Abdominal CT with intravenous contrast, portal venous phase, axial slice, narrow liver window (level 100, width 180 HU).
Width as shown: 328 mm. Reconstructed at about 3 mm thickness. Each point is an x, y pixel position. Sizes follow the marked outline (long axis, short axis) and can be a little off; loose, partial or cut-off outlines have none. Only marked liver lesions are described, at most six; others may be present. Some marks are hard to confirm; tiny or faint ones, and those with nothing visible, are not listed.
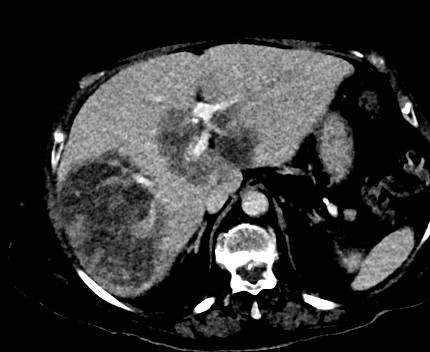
One marked liver lesion appears as two separate parts on this slice. (1a) 106 by 78 mm ovoid hypoattenuating part in the right hepatic lobe, at (116, 225). (1b) Hypoattenuating part, 78 by 56 mm overall, in the liver, at (235, 146). Part 1a's attenuation is about 55 HU; the adjacent liver is about 115 HU. It is partially enhancing, ranging from about 35 to 95 HU.